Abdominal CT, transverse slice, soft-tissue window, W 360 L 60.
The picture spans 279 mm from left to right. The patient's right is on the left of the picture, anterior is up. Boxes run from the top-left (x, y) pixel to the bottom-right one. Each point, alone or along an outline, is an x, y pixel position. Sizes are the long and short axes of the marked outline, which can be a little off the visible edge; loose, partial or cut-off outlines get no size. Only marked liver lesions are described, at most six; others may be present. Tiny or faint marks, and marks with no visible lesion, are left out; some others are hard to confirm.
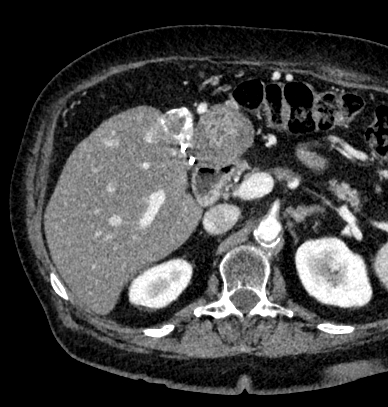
Description: A round hyperattenuating lesion is seen in the liver; it measures about 22 x 21 mm on this slice. It measures about 110 HU against about 70 HU in the liver around it. Its attenuation is heterogeneous. Its bounding box is (163, 107) to (191, 135).
Impression: Round hyperattenuating lesion, 2.2 cm, in the liver.